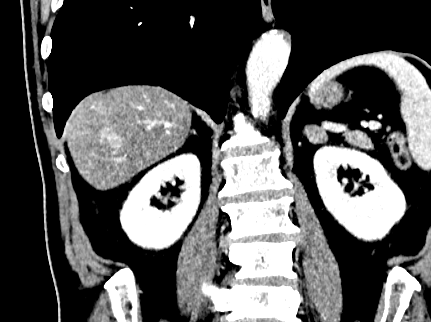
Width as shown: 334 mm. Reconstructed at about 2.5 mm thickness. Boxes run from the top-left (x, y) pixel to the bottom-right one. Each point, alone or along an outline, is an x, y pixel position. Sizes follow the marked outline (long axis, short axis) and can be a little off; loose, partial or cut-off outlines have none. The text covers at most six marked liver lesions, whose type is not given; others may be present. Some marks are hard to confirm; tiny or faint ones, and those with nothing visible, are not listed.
CT abdomen, coronal reconstruction, narrow liver window (level 40, width 180 HU).
FINDINGS: This plane shows a hyperattenuating lesion in the right lobe. Its attenuation is about 95 HU; the adjacent liver is about 60 HU. Position: (107, 134).
Impression: Hyperattenuating lesion in the right lobe.